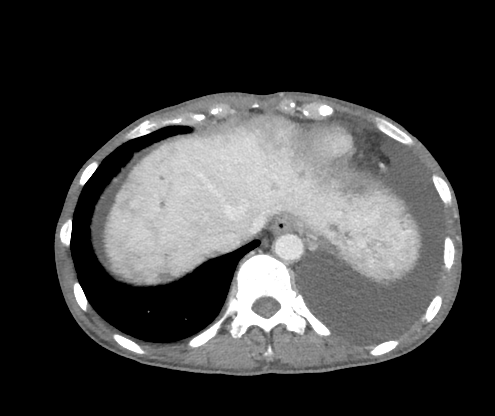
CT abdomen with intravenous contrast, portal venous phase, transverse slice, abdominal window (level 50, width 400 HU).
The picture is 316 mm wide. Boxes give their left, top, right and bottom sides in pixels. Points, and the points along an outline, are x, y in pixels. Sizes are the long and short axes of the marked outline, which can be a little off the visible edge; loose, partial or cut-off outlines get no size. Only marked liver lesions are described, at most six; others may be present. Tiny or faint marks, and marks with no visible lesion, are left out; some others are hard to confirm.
At least two marked liver lesions are seen on this slice. (1) 6 mm hypoattenuating lesion in the liver, within left=329, top=224, right=337, bottom=231. (2) 3 mm hypoattenuating lesion in the liver, within left=272, top=184, right=275, bottom=188. Both are too small to characterize.